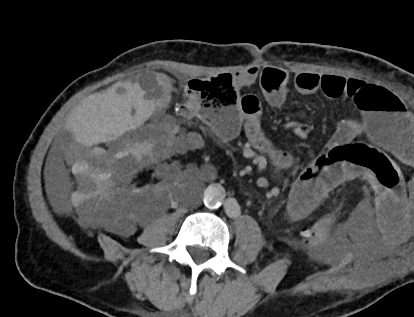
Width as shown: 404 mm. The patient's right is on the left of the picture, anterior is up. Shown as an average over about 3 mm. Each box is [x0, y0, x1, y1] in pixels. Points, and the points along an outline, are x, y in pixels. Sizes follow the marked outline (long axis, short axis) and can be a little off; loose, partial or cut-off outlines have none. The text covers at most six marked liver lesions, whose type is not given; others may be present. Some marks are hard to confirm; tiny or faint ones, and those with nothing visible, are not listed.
CT abdomen, portal venous phase, axial slice, soft-tissue window.
This slice shows four marked areas, which belong to three liver lesions. (1a) Hypoattenuating part, in the liver, at (153, 90). It is larger on the slices above. (2) Hypoattenuating focal lesion in the right hepatic lobe, at (67, 137). This slice passes near its lower end. (1b) Hypoattenuating part, in the liver, at (121, 90). It is larger on the slices above. (3) Hypoattenuating lesion in the liver, at (133, 112). It is larger on the slices above. Part 1a measures about 15 HU against about 75 HU in the liver around it. Its outline is notched, as when neighboring lesions touch.